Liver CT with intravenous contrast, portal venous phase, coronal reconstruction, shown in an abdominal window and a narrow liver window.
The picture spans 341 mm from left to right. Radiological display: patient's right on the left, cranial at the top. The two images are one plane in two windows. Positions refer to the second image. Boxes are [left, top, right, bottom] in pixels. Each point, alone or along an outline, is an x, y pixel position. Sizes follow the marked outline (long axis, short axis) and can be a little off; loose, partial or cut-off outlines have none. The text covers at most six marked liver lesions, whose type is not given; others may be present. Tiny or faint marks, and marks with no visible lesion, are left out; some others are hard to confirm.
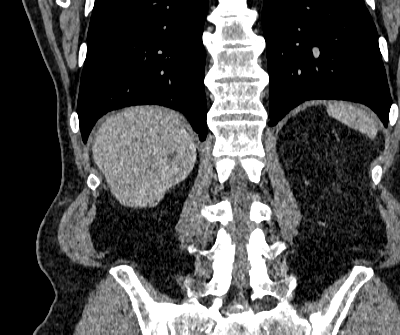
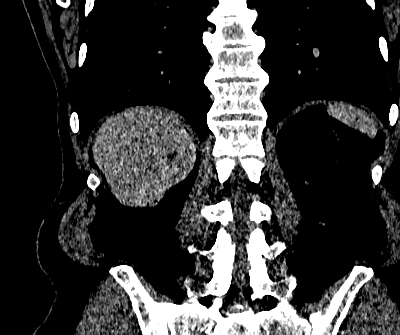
There is a large lesion in the right liver lobe, subcapsular. It enhances unevenly, from about 45 to 100 HU. Position: (140, 149).